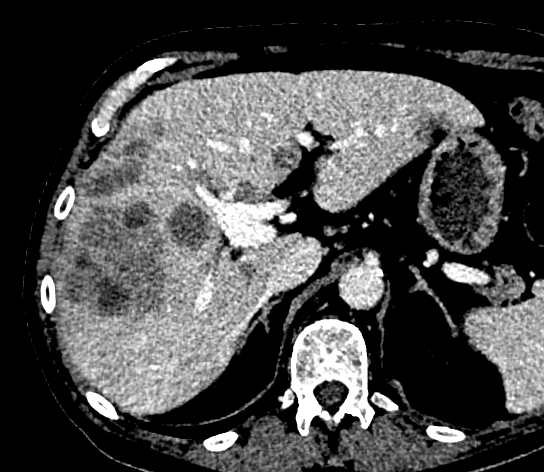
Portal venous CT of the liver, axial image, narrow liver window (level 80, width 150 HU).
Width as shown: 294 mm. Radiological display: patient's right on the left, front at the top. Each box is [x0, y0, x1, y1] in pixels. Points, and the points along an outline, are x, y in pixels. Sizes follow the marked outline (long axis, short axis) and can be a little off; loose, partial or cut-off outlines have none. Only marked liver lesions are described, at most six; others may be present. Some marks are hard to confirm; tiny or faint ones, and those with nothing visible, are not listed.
{"findings": "There are at least seven marked areas on this slice; they are parts of at least five liver lesions. (1a) Lobulated hypoattenuating part in the right hepatic lobe, 9.0 x 6.4 cm overall, outline 189,201 205,209 210,230 194,248 164,236 159,263 165,286 156,309 103,317 88,304 72,302 63,295 60,253 75,240 81,224 97,206 143,203 164,235 173,211. (1b) Hypoattenuating part in the right lobe, 5.6 x 2.1 cm overall, outline 154,122 161,124 162,132 152,139 146,154 146,179 138,184 120,188 103,198 93,198 86,195 82,188 83,177 95,170 113,166 117,162 118,154 124,145 132,138 146,134. (2) Hypoattenuating lesion, in the left hepatic lobe, at (428, 125). (3) Rounded hypoattenuating lesion, 1.4 x 1.2 cm, in the left hepatic lobe, subcapsular, outline 281,149 293,151 298,157 296,166 290,171 281,170 274,163 274,154. (4) 0.9 x 0.7 cm hypoattenuating lesion in the right liver lobe, outline 244,263 250,264 255,270 253,276 250,278 245,276 241,270 241,266. (1c) Hypoattenuating part in the right liver lobe, at (248, 192).", "appearance": "Part 1a is hypoattenuating to the liver parenchyma by about 35 HU (65 versus 100 HU). It could be a cluster of lesions or two adjacent lesions that have merged.", "impression": "Multiple liver lesions in both lobes, up to 9.0 cm here. All are hypoattenuating to the liver."}